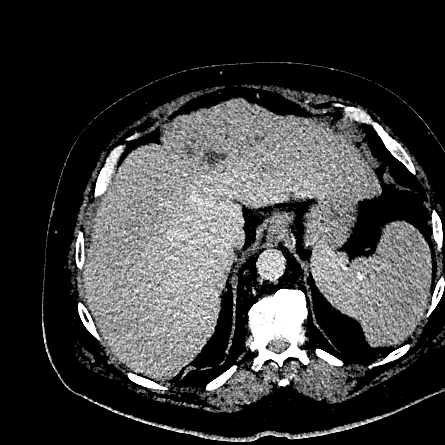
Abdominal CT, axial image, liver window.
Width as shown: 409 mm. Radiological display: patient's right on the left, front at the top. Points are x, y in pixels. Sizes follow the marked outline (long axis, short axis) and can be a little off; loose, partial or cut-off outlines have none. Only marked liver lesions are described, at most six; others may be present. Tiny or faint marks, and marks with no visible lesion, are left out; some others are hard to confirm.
- Findings: Lesion in the liver, about 22 by 17 mm.
- Impression: Lesion in the liver, 2.2 cm on this slice.